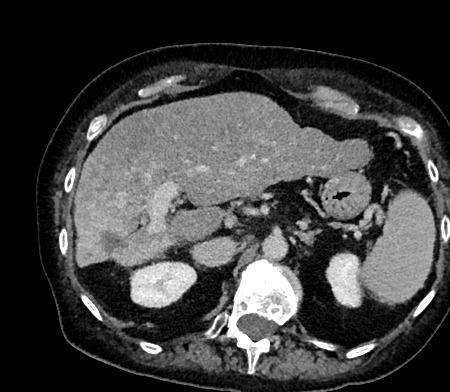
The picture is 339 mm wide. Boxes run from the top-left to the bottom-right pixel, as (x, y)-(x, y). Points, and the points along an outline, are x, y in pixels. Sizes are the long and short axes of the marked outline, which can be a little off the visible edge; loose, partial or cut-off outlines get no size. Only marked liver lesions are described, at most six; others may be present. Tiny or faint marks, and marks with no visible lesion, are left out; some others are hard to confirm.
CT of the liver, axial slice, abdominal window (level 60, width 360 HU).
- Findings: This slice shows a hypoattenuating lesion in the right lobe, about 21 x 16 mm.
- Position: Its edge follows (106, 231) (114, 233) (122, 238) (126, 243) (126, 247) (118, 252) (105, 252) (101, 248) (99, 243) (102, 233).
- Impression: Hypoattenuating lesion in the right lobe, up to 2.1 cm here.